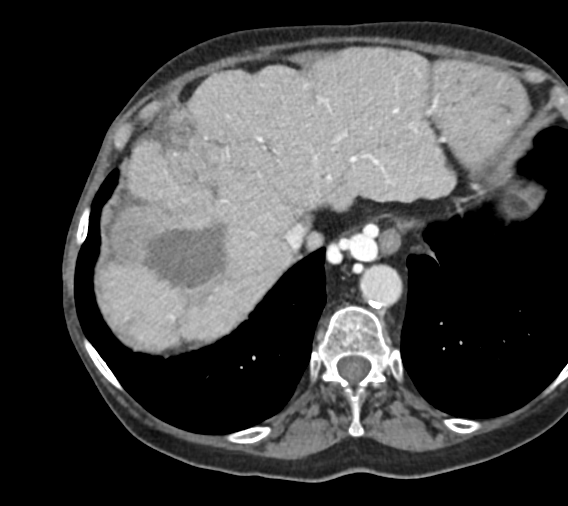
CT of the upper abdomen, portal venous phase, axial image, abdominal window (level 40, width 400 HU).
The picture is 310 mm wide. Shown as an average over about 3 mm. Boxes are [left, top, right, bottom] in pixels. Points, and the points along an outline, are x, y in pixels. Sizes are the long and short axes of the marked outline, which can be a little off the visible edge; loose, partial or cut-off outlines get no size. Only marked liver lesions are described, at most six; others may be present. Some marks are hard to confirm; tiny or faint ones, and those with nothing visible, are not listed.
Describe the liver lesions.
Ovoid hypoattenuating lesion in the right lobe, about 4.8 x 3.5 cm.
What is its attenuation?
It is hypoattenuating to the liver parenchyma by about 75 HU (40 versus 115 HU). It is well circumscribed.
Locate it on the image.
Position: [145, 223, 226, 288].